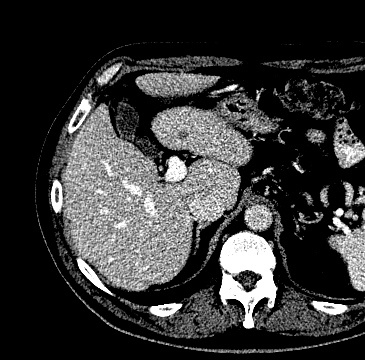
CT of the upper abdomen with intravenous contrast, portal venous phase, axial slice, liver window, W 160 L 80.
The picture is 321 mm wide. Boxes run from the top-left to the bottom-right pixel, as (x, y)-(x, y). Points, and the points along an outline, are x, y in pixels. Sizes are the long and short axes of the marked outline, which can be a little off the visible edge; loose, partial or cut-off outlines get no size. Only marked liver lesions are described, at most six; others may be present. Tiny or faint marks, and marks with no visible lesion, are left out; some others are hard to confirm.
Description: This slice shows a hypoattenuating lesion in the liver, about 9 x 7 mm. At this size it is too small to characterize. Its outline runs through (181, 131) (185, 131) (187, 133) (185, 138) (181, 139) (178, 136) (179, 132).
Impression: Hypoattenuating lesion, 9 mm, in the liver.